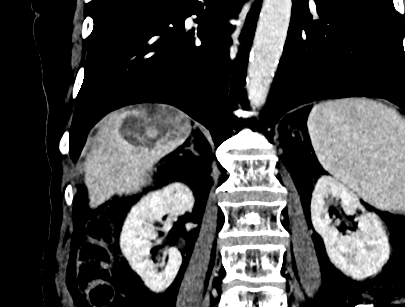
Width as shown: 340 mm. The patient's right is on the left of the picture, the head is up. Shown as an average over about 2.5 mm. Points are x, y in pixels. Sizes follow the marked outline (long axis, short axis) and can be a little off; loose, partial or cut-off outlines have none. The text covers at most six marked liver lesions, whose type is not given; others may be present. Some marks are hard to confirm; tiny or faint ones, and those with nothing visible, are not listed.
CT of the upper abdomen with intravenous contrast, portal venous phase, coronal reconstruction, liver window, W 150 L 70.
Description: This plane shows an ovoid hypoattenuating, poorly enhancing mass lesion in the right lobe, abutting the liver capsule, about 5.8 x 3.8 cm. Its attenuation is about 55 HU; the adjacent liver is about 95 HU.
Conclusion: Ovoid hypoattenuating, poorly enhancing mass lesion, 5.8 cm, in the right lobe.